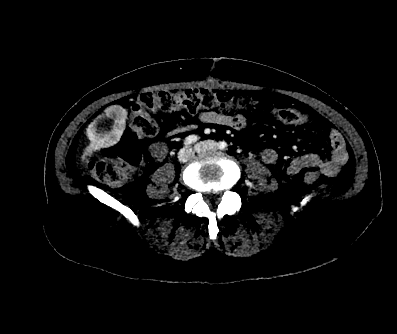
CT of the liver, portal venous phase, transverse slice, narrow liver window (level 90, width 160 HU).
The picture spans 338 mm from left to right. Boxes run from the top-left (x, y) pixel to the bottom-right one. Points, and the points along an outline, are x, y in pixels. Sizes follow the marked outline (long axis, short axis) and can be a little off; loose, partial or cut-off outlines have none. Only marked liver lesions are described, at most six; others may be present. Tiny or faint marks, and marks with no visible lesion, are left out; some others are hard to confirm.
FINDINGS: This slice shows a lesion in the right lobe, anteriorly. It is partially enhancing, ranging from about 25 to 125 HU. Position: (108, 127).
IMPRESSION: Lesion in the right lobe on this slice.